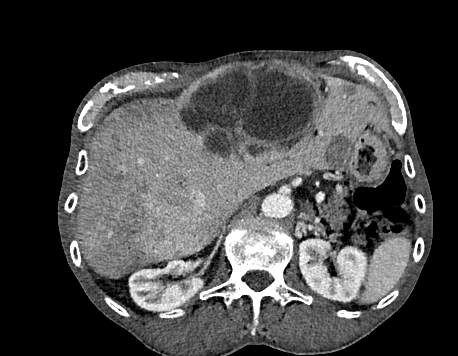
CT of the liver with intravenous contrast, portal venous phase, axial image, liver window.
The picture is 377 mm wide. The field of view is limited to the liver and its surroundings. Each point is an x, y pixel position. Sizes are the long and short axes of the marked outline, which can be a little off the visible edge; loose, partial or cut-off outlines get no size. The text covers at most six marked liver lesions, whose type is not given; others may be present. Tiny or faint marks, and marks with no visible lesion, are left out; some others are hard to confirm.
On this image: This slice shows at least four marked liver lesions. (1) Oval hypoattenuating mass lesion, 117 x 74 mm, mainly in the left lobe, at (247, 110). (2) Hypoattenuating lesion, 28 x 23 mm, in the left liver lobe, at (339, 152). (3) Lobulated faintly hypoattenuating lesion, in the right hepatic lobe, at (172, 194). This slice passes near its lower end. (4) Slightly hypoattenuating focal lesion mostly in the right hepatic lobe, at (137, 110). Lesion 1's attenuation is about 30 HU; the adjacent liver is about 90 HU.
IMPRESSION: Multiple liver lesions in both lobes, up to 11.7 cm here. All are hypoattenuating to the liver.